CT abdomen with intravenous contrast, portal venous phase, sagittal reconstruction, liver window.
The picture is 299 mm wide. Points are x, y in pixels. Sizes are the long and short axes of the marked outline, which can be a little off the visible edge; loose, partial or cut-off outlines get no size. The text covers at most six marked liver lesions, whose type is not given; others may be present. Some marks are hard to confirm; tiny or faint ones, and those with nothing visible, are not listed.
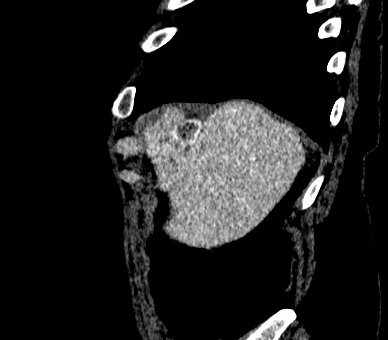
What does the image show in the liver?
This plane shows a hypoattenuating focal lesion in the right hepatic lobe.
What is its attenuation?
It measures about 65 HU against about 120 HU in the liver around it.
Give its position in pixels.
Position: (187, 132).